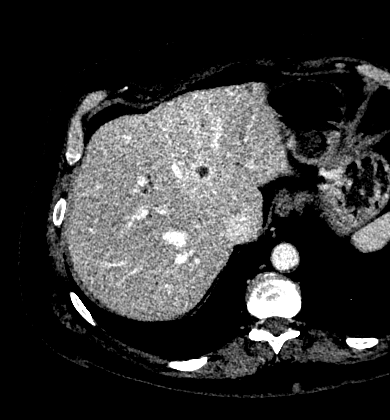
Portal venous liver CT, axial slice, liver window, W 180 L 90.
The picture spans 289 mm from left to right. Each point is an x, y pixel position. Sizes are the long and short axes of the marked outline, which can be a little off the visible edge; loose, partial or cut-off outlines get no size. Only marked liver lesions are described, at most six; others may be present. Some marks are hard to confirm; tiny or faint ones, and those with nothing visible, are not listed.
- Findings: A hypoattenuating focal lesion is seen in the liver. It is larger on the slices below.
- Position: (202, 171).
- Impression: Hypoattenuating focal lesion in the liver.